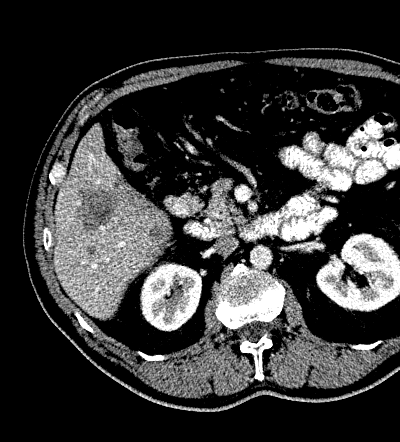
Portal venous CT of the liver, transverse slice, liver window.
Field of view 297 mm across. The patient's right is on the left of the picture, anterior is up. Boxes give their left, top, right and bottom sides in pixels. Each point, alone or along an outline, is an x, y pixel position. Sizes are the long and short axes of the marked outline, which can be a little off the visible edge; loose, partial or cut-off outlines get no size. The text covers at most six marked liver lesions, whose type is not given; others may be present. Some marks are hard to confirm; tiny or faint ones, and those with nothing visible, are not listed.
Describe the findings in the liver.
This slice shows three marked liver lesions. (1) Poorly enhancing, hypoattenuating mass lesion, 36 x 33 mm, in the right liver lobe, outline (89, 185) (94, 185) (114, 191) (120, 198) (118, 210) (112, 220) (105, 225) (101, 225) (95, 229) (90, 230) (84, 228) (81, 224) (77, 217) (76, 211) (79, 204) (78, 192) (80, 189). (2) Hypoattenuating lesion in the right lobe, subcapsular, at (159, 234). This slice passes near its lower end. (3) 5 mm hypoattenuating lesion in the right liver lobe, outline (90, 248) (94, 250) (93, 253) (89, 253) (88, 250). Lesion 3 is too small to characterize.
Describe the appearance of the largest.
Lesion 1 measures about 50 HU against about 85 HU in the liver around it.